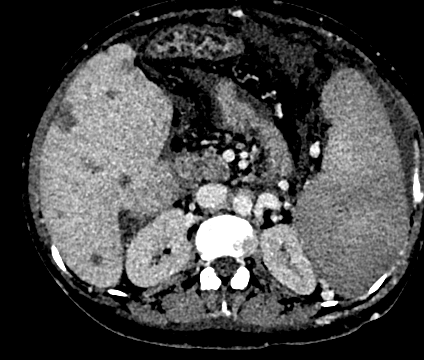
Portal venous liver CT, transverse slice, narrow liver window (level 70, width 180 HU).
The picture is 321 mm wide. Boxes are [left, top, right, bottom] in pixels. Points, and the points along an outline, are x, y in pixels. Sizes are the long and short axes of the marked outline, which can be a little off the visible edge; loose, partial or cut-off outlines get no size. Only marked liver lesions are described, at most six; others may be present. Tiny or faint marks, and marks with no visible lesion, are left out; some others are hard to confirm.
- Findings: This slice shows at least six marked liver lesions. (1) 24 by 18 mm ovoid hypoattenuating, poorly enhancing focal lesion in the right hepatic lobe, anteriorly, within [53, 101, 77, 132]. (2) Oval poorly enhancing, hypoattenuating lesion in the liver, at (127, 66). It is larger on the slices above. (3) Round hypoattenuating focal lesion, 11 by 10 mm, in the right hepatic lobe, within [118, 174, 131, 187]. (4) Hypoattenuating lesion, 10 by 9 mm, in the right liver lobe, posteriorly, within [91, 253, 102, 265]. (5) Hypoattenuating lesion, 8 mm, in the right liver lobe, anteriorly, within [106, 89, 116, 99]. (6) Hypoattenuating focal lesion, in the right hepatic lobe, at (92, 167). At this size, lesion 5 is too small to characterize.
- Appearance: Lesion 1 is hypoattenuating to the liver parenchyma by about 45 HU (50 versus 95 HU).
- Impression: Multiple liver lesions, up to 2.4 cm here. All are hypoattenuating to the liver.